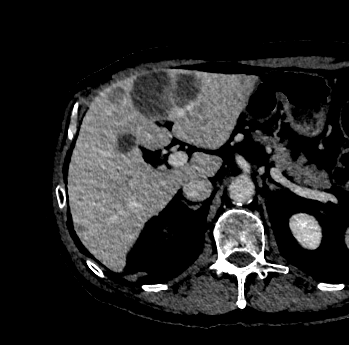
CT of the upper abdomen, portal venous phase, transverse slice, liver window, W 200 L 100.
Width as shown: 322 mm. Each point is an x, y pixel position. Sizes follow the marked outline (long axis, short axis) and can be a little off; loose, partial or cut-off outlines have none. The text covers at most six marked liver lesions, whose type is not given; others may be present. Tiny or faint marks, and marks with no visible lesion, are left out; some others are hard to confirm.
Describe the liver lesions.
This slice shows at least four marked areas, which belong to at least three liver lesions. (1a) Hypoattenuating, poorly enhancing part, 66 x 48 mm, in the liver, at (154, 94). (2) Round poorly enhancing, hypoattenuating lesion, in the right lobe, at (126, 141). This slice passes near its lower end. (1b) 17 x 15 mm rounded hypoattenuating part in the right lobe, anteriorly, at (116, 96). (3) Hypoattenuating lesion, in the right liver lobe, toward the back, at (80, 227).
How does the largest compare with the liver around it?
Part 1a is hypoattenuating to the liver parenchyma by about 55 HU (50 versus 105 HU).